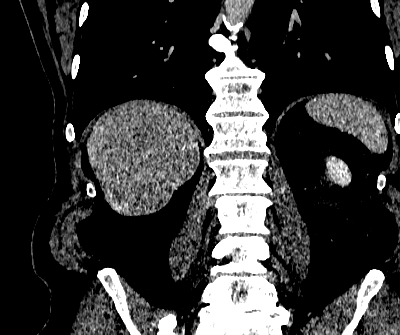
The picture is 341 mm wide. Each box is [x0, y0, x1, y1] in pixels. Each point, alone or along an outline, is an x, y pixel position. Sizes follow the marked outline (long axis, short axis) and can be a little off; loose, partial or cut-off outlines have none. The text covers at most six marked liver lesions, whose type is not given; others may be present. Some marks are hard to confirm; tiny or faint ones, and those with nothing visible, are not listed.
Portal venous CT of the liver, coronal reconstruction, liver window, W 180 L 90.
{"findings": "This plane shows a large mass in the right lobe.", "appearance": "It enhances unevenly, from about 50 to 105 HU.", "position": "(139, 151).", "impression": "Large mass in the right lobe on this plane."}